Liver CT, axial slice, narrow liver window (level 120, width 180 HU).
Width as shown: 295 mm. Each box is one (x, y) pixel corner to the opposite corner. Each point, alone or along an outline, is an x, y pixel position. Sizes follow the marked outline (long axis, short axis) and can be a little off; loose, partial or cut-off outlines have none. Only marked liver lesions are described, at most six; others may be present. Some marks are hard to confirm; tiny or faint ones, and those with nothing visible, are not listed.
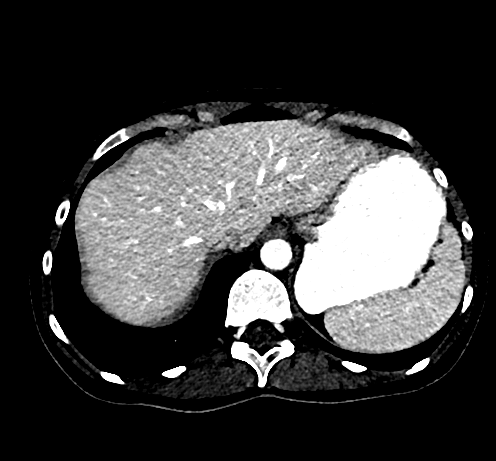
FINDINGS: No liver lesion is outlined on this slice. The liver measures about 150 HU.